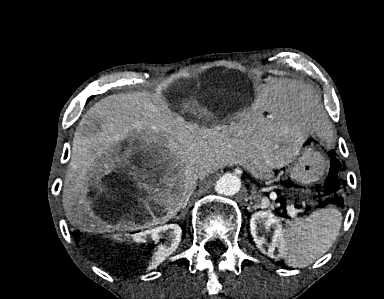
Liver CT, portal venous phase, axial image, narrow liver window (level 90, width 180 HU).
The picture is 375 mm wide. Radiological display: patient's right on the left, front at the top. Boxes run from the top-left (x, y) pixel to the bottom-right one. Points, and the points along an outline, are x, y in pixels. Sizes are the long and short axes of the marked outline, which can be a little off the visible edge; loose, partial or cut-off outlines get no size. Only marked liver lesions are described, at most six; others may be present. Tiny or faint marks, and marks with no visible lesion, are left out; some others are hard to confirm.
{"findings": "This slice shows four marked areas, which belong to three liver lesions. (1a) Hypoattenuating part, 103 x 88 mm, mainly in the right lobe, outline 142,129 162,134 168,148 179,158 183,166 182,194 167,208 165,215 154,216 144,224 122,221 108,223 96,216 91,209 86,195 91,184 88,172 97,156 132,131. (2) Oval poorly enhancing, hypoattenuating lesion, 90 x 62 mm, in the left lobe, outline 200,65 227,66 246,74 252,82 254,87 254,98 252,103 248,107 238,111 235,114 234,119 228,124 217,124 209,127 200,126 196,123 185,120 181,115 173,112 168,107 168,104 162,92 163,90 182,72. (1b) 23 x 18 mm faintly hypoattenuating part in the right liver lobe, outline 92,116 95,116 100,119 101,129 93,134 84,135 81,132 81,127 85,121 85,119. (3) Faintly hypoattenuating focal lesion in the left lobe, at (284, 143).", "appearance": "Part 1a measures about 60 HU against about 100 HU in the liver around it. It enhances only in part, measuring from about 25 to 85 HU.", "impression": "Multiple liver lesions in both lobes, up to 10.3 cm here. All are hypoattenuating to the liver."}